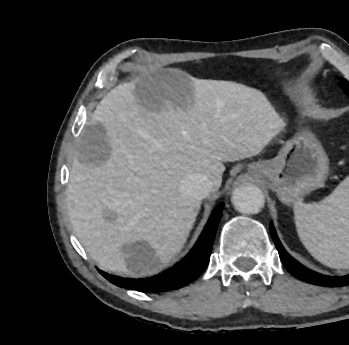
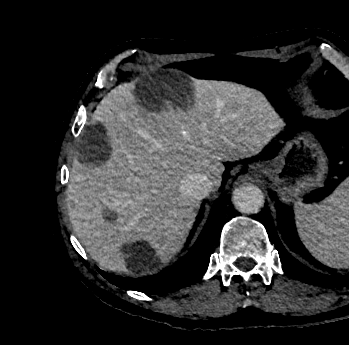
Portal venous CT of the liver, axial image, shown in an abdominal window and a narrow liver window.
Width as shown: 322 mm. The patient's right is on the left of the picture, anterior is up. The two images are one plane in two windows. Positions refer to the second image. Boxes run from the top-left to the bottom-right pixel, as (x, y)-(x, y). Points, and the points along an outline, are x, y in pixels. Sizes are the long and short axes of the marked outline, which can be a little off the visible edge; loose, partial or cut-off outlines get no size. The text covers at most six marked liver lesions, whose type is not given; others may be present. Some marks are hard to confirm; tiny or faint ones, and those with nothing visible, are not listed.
- Findings: Four focal liver lesions are marked on this slice. (1) 5.8 x 4.2 cm oval poorly enhancing, hypoattenuating mass lesion in the liver, subcapsular, outline (155, 69) (177, 70) (184, 73) (191, 79) (194, 93) (194, 102) (190, 108) (186, 110) (170, 108) (165, 111) (152, 112) (146, 111) (138, 106) (133, 93) (135, 82) (141, 75). (2) 4.2 x 3.5 cm poorly enhancing, hypoattenuating lesion in the right liver lobe, outline (94, 123) (100, 123) (104, 126) (109, 138) (111, 148) (111, 153) (109, 158) (97, 166) (86, 165) (80, 163) (77, 160) (73, 150) (73, 144) (83, 127) (87, 124). (3) Hypoattenuating lesion, 4.1 x 3.2 cm, in the right lobe, toward the back, subcapsular, outline (137, 240) (143, 240) (147, 242) (154, 249) (160, 260) (160, 267) (158, 270) (149, 274) (133, 275) (126, 268) (123, 255) (121, 252) (121, 247) (124, 243). (4) Hypoattenuating lesion, 1.6 x 1.2 cm, in the right hepatic lobe, outline (106, 208) (116, 212) (117, 218) (115, 221) (109, 222) (103, 218) (102, 212).
- Appearance: Lesion 1's attenuation is about 45 HU; the adjacent liver is about 105 HU.
- Impression: Multiple liver lesions in both lobes, up to 5.8 cm here. All are hypoattenuating to the liver.